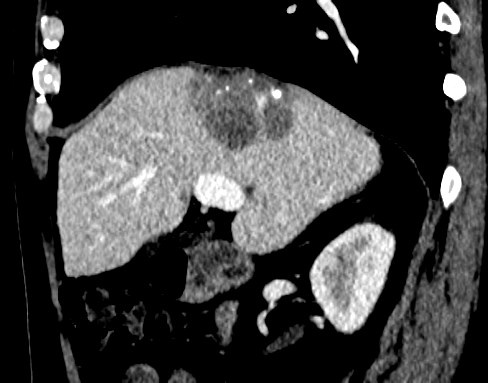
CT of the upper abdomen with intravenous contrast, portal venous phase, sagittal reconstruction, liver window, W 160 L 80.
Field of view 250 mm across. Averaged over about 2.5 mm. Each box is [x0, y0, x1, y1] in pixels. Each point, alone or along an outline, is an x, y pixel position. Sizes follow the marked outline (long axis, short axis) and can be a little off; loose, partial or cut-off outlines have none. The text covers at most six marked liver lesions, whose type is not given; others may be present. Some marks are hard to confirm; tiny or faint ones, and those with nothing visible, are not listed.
Two focal liver lesions are marked on this plane. (1) Hypoattenuating lesion, 56 by 42 mm, in the liver, subcapsular, within [189, 66, 291, 151]. (2) Hypoattenuating lesion in the right liver lobe, at (250, 193). Lesion 1 measures about 65 HU against about 105 HU in the liver around it.